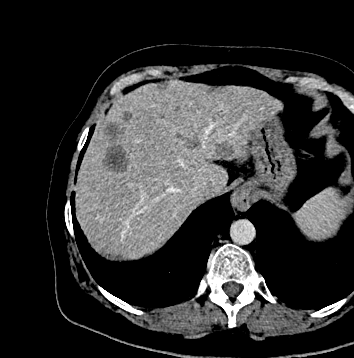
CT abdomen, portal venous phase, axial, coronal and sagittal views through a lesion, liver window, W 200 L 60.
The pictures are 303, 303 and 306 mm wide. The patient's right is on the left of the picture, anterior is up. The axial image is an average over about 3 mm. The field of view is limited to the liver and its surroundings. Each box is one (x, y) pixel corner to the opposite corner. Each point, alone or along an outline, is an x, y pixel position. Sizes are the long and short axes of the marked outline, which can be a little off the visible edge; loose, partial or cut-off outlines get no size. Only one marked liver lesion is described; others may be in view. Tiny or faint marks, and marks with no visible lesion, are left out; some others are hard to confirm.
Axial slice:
There is a rounded poorly enhancing, hypoattenuating focal lesion in the right lobe, measuring about 24 by 22 mm. Its attenuation is about 40 HU; the adjacent liver is about 75 HU. Its bounding box is (103, 145) to (128, 171).
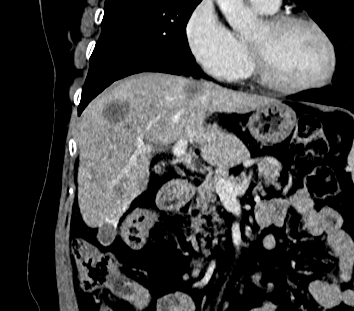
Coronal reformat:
23 by 20 mm. It lies within (103, 99) to (128, 123).
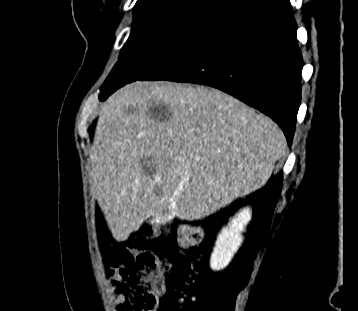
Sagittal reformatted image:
26 by 19 mm. Location on the image: (145, 98) to (172, 122).
IMPRESSION: The lesion spans 22 mm transverse, 24 mm anteroposterior and 22 mm craniocaudal, volume about 5.8 mL.